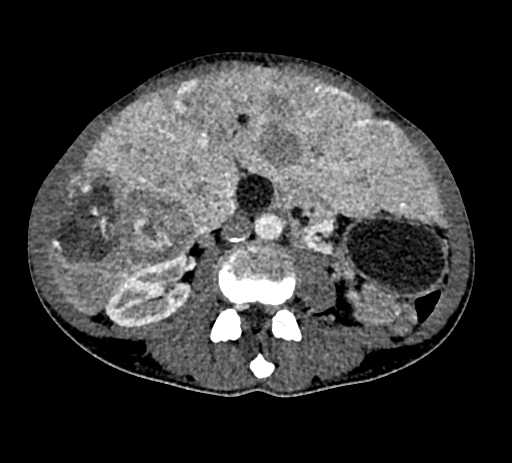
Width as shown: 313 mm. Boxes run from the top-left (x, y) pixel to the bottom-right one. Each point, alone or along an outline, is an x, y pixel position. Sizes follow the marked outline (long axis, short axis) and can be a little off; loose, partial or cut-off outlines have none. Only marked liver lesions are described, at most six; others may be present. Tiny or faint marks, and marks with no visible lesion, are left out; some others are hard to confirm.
CT of the liver, portal venous phase, axial image, narrow liver window (level 90, width 200 HU).
There are at least five marked areas on this slice; they are parts of at least four liver lesions. (1) 86 by 55 mm hypoattenuating lesion in the right lobe, within (54, 173) to (193, 264). (2a) Hypoattenuating part mostly in the left hepatic lobe, at (279, 147). This slice passes near its upper end. (3) Faintly hypoattenuating focal lesion in the right lobe, at (92, 291). (2b) Hypoattenuating part in the liver, at (200, 190). It is larger on the slices below. (4) Hypoattenuating lesion in the left lobe, at (362, 179). It is larger on the slices below. Lesion 1 is hypoattenuating to the liver parenchyma by about 30 HU (70 versus 100 HU). It enhances only in part, measuring from about 35 to 115 HU.